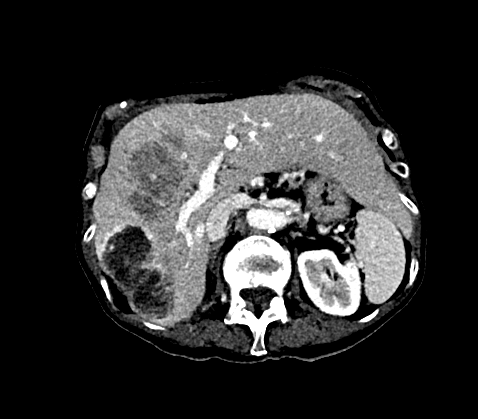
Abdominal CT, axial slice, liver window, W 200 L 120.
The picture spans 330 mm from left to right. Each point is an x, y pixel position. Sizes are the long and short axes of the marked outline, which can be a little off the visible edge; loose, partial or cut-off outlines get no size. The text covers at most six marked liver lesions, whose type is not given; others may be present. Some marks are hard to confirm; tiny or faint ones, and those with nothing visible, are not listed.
Findings: Two focal liver lesions are marked on this slice. (1) Hypoattenuating mass, 68 by 36 mm, in the right hepatic lobe, at (128, 258). (2) 62 by 39 mm hypoattenuating lesion mainly in the right lobe, at (159, 174). Lesion 1 is hypoattenuating to the liver parenchyma by about 85 HU (55 versus 140 HU). Its attenuation is heterogeneous, from about 30 to 110 HU.
IMPRESSION: Two liver lesions in the right lobe, the largest 6.8 cm on this slice.